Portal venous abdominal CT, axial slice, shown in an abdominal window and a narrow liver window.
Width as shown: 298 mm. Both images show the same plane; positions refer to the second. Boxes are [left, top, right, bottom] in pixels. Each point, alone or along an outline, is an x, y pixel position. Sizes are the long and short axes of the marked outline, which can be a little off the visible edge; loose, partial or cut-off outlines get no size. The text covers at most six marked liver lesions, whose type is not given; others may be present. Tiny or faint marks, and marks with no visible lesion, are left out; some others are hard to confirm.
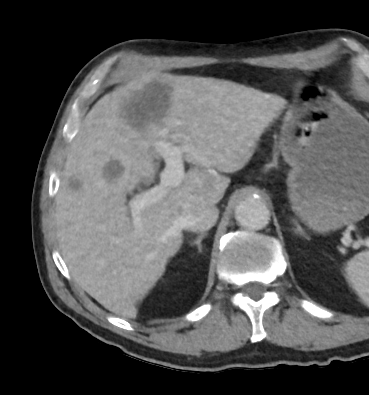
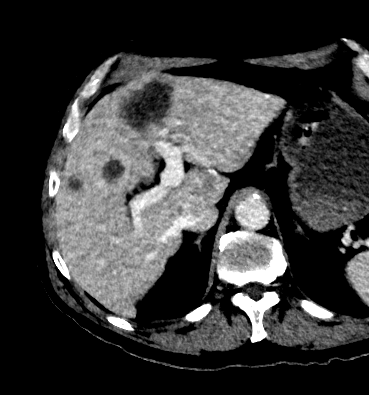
{"findings": "This slice shows three marked liver lesions. (1) Hypoattenuating focal lesion, 48 by 35 mm, in the liver, outline 151,80 164,80 171,85 172,87 170,96 171,105 168,114 162,124 151,125 145,129 138,130 130,126 121,117 119,104 121,100 132,91 140,89. (2) Hypoattenuating lesion, 18 by 16 mm, in the right liver lobe, outline 111,160 117,160 123,167 123,171 119,177 112,180 107,180 102,174 102,169 104,165. (3) Rounded hypoattenuating focal lesion, in the right hepatic lobe, at (74, 184). This slice passes near its lower end.", "appearance": "Lesion 1 is hypoattenuating to the liver parenchyma by about 60 HU (20 versus 80 HU).", "impression": "Multiple liver lesions, up to 4.8 cm here. All are hypoattenuating to the liver."}